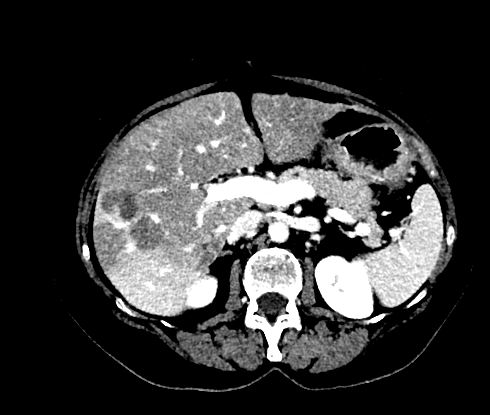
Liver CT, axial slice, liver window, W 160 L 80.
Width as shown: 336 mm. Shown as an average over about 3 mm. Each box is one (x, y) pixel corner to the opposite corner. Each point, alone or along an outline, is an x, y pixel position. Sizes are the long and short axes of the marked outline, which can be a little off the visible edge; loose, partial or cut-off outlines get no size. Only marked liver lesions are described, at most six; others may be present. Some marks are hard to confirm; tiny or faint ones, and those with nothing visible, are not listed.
Findings: This slice shows at least two marked liver lesions. (1) Hypoattenuating lesion in the right hepatic lobe, 57 by 22 mm overall, outline 113,190 127,190 131,192 134,195 138,206 136,217 149,217 164,225 170,234 170,242 163,247 154,249 141,249 137,247 129,234 130,226 134,220 124,219 115,213 109,213 101,206 102,196 105,193. (2) Oval hypoattenuating lesion mostly in the right hepatic lobe, at (205, 253). It is larger on the slices above. Lesion 1 is hypoattenuating to the liver parenchyma by about 25 HU (70 versus 95 HU). It could be a cluster of lesions or two adjacent lesions that have merged.
Summary: Multiple liver lesions in the right lobe, up to 5.7 cm here.